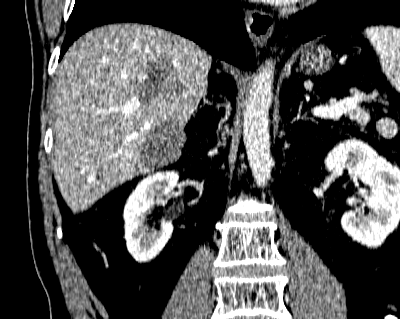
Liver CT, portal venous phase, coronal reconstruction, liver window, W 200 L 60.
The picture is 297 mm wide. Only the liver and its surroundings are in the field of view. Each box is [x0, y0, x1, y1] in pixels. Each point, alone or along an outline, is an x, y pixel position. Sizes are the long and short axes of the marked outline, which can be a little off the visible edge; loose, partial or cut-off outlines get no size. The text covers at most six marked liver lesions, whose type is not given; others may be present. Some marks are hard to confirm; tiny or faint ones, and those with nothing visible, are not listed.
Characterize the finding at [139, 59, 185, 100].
Rounded poorly enhancing, hypoattenuating lesion in the right lobe, about 35 by 33 mm. It measures about 55 HU against about 90 HU in the liver around it.
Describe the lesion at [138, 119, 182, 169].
Oval hypoattenuating, poorly enhancing lesion in the right liver lobe, subcapsular, about 42 by 28 mm. It measures about 50 HU against about 95 HU in the liver around it.